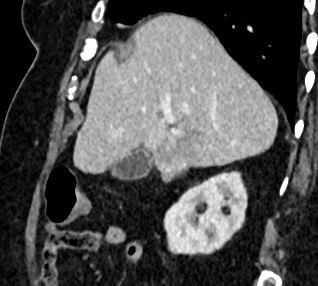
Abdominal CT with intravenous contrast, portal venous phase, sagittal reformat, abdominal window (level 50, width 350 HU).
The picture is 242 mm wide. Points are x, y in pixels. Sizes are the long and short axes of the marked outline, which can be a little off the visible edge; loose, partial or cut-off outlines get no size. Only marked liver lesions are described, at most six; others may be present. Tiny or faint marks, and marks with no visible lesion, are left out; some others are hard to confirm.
FINDINGS: There is a lobulated hypoattenuating mass lesion in the right hepatic lobe. It measures about 85 HU against about 115 HU in the liver around it. It could be a cluster of lesions or two adjacent lesions that have merged. Position: (166, 153).
Impression: Lobulated hypoattenuating mass lesion in the right hepatic lobe on this plane.